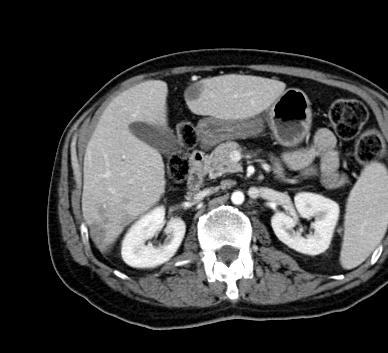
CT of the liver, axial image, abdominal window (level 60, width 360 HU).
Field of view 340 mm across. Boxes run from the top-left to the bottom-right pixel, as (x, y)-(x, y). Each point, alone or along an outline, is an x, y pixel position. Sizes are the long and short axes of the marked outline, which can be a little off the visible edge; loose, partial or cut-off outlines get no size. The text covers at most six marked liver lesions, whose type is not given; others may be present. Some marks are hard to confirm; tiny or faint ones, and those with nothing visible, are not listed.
On this image: There are four marked areas on this slice; they are parts of three liver lesions. (1a) Hypoattenuating part in the right liver lobe, at (99, 233). This slice passes near its lower end. (2) 1.5 x 1.0 cm hypoattenuating lesion in the left lobe, abutting the liver capsule, outline (198, 86) (200, 87) (199, 95) (194, 99) (189, 99) (186, 95) (187, 91) (191, 88). (1b) Hypoattenuating part, in the right lobe, at (101, 210). This slice passes near its lower end. (3) Hypoattenuating lesion, 0.5 cm, in the right liver lobe, outline (125, 198) (128, 200) (127, 202) (124, 202) (123, 199). Lesion 3 is too small to characterize. Part 1a's attenuation is about 70 HU; the adjacent liver is about 115 HU.
Impression: Multiple liver lesions in both lobes. All are hypoattenuating to the liver.